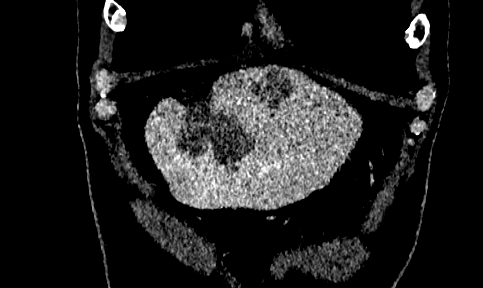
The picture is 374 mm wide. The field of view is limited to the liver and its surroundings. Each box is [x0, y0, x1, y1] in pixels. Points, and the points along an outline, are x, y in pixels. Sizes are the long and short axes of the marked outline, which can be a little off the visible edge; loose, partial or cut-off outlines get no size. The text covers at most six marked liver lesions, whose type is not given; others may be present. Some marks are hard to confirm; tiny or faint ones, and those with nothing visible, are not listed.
CT of the upper abdomen, portal venous phase, coronal reformatted image, narrow liver window (level 90, width 150 HU).
FINDINGS: This plane shows three marked areas, which belong to two liver lesions. (1a) Lobulated hypoattenuating, poorly enhancing part mostly in the left hepatic lobe, 60 by 41 mm overall, within [177, 115, 254, 171]. (2) 31 by 29 mm hypoattenuating lesion in the left lobe, within [254, 69, 291, 108]. (1b) Hypoattenuating, poorly enhancing part in the liver, at (198, 107). Part 1a measures about 50 HU against about 105 HU in the liver around it. Its outline is notched, as when neighboring lesions touch. It is well circumscribed.
Conclusion: Multiple liver lesions, up to 6.0 cm here. All are hypoattenuating to the liver.